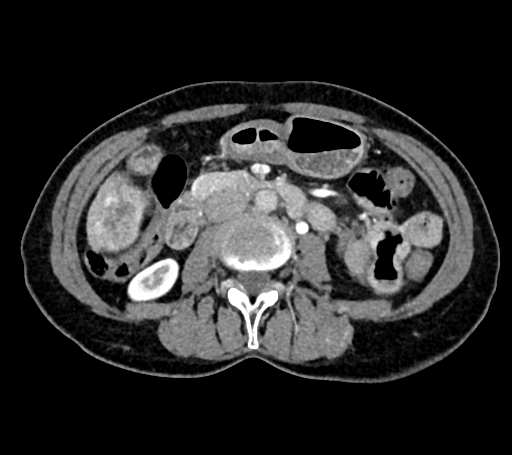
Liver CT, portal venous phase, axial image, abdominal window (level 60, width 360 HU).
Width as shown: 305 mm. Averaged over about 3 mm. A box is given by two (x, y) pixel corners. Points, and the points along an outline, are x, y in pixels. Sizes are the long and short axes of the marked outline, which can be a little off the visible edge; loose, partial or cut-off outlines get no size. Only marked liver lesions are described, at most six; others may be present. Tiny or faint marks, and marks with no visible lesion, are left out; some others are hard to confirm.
Findings: A hypoattenuating lesion is seen in the right hepatic lobe. It is larger on the slices above. It measures about 90 HU against about 115 HU in the liver around it. It shows heterogeneous contrast enhancement, from about 55 to 120 HU. Location on the image: (121, 215).
IMPRESSION: Hypoattenuating lesion in the right hepatic lobe on this slice.